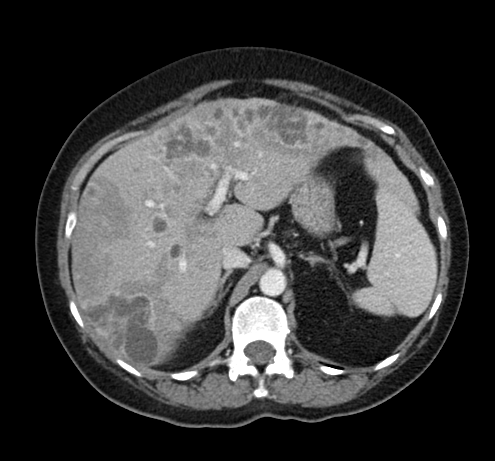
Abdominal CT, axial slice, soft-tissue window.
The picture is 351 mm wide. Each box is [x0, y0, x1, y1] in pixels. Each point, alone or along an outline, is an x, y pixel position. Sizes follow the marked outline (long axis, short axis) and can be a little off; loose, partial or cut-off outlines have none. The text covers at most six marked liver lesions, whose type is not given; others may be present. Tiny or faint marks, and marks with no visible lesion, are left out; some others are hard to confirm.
On this image: There are at least seven marked areas on this slice; they are parts of at least three liver lesions. (1) Large hypoattenuating mass lesion mostly in the left hepatic lobe, at (281, 127). (2a) Large lobulated hypoattenuating part, in the right hepatic lobe, posteriorly, at (124, 320). (2b) Hypoattenuating part in the right hepatic lobe, at (103, 216). (2c) Hypoattenuating part, in the right liver lobe, at (90, 269). (2d) Hypoattenuating part in the right liver lobe, at (202, 231). (2e) Round hypoattenuating part, 1.1 x 1.0 cm, in the right lobe, outline 155,218 160,218 165,221 164,230 154,230 153,221. Lesion 1 measures about 65 HU against about 100 HU in the liver around it. Its attenuation is heterogeneous, from about 20 to 110 HU. It could be a cluster of lesions or two adjacent lesions that have merged.
Impression: Multiple liver lesions in both lobes. All are hypoattenuating to the liver.